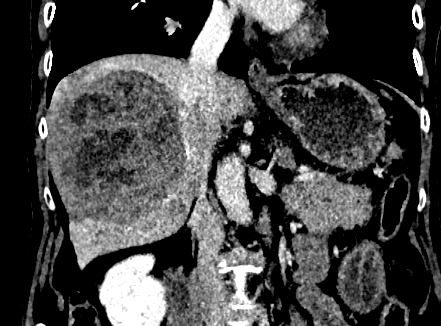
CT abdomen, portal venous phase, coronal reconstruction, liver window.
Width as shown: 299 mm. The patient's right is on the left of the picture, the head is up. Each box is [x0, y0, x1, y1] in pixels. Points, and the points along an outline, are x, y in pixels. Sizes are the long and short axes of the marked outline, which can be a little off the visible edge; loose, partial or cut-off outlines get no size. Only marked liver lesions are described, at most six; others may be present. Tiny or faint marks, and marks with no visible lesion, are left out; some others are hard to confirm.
On this image: This plane shows two marked liver lesions. (1) Large hypoattenuating lesion in the right liver lobe, at (120, 143). (2) Hypoattenuating lesion, 1.1 x 0.9 cm, in the liver, within [169, 201, 184, 213]. Lesion 1 measures about 55 HU against about 95 HU in the liver around it. It is partially enhancing, ranging from about 25 to 80 HU.
Impression: Two liver lesions on this plane.